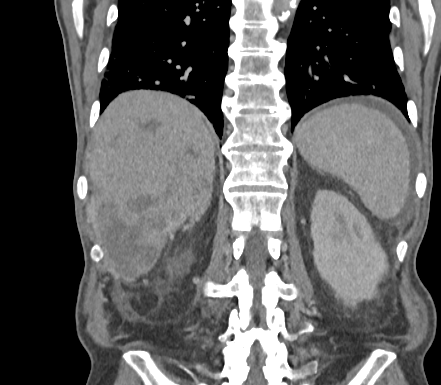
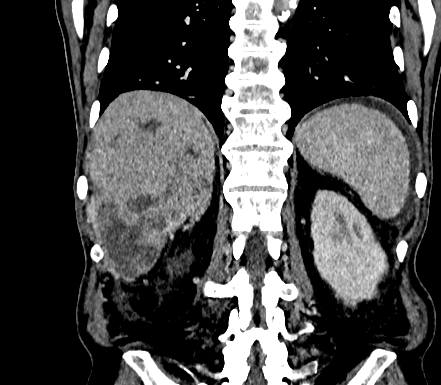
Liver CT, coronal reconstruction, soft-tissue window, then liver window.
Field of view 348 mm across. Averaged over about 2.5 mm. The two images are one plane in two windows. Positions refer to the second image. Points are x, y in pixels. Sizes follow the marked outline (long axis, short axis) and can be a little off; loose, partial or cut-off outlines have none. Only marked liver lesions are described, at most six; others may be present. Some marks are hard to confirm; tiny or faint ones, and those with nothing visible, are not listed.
This plane shows at least two marked areas that join into one lesion outside it. (1a) Large heterogeneous part, in the right liver lobe, subcapsular, at (151, 143). (1b) Hypoattenuating part, 1.7 x 1.3 cm, in the right hepatic lobe, at (156, 221). Part 1a may consist of adjoining lesions.